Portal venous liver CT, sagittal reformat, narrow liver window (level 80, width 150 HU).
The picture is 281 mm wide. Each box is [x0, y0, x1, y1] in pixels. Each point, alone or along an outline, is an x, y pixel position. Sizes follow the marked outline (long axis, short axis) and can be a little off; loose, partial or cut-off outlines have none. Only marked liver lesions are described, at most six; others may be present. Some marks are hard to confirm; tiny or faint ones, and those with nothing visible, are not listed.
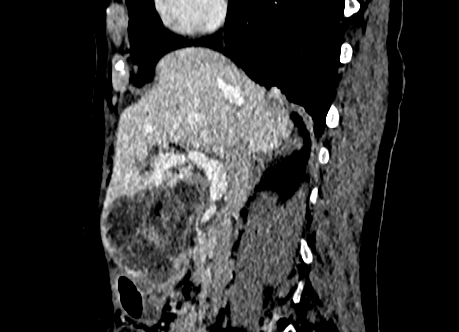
Large lobulated poorly enhancing, hypoattenuating lesion in the liver. It is hypoattenuating to the liver parenchyma by about 50 HU (45 versus 95 HU). Its outline is notched, as when neighboring lesions touch. Location on the image: (143, 228).